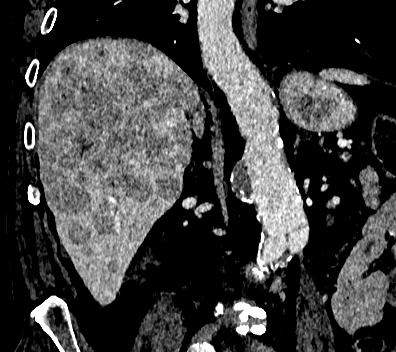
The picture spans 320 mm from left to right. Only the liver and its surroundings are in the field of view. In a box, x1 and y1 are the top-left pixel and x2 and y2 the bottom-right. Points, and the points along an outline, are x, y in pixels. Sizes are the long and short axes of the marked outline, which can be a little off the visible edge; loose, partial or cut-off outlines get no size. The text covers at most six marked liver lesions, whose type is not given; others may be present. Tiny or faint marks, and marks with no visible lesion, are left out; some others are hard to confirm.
Portal venous liver CT, coronal reformat, liver window, W 180 L 80.
At least three marked liver lesions are seen on this plane. (1) Large hypoattenuating lesion in the right lobe, at (98, 140). (2) Hypoattenuating focal lesion, 1.2 x 1.1 cm, in the right hepatic lobe, outline 100,46 105,48 108,53 107,57 104,58 103,60 99,60 95,56 95,49. (3) 1.0 x 0.9 cm hypoattenuating lesion in the right lobe, outline 110,261 116,261 118,263 119,267 116,271 111,271 108,269 107,265. Lesion 1 is hypoattenuating to the liver parenchyma by about 25 HU (70 versus 95 HU). It may consist of adjoining lesions.